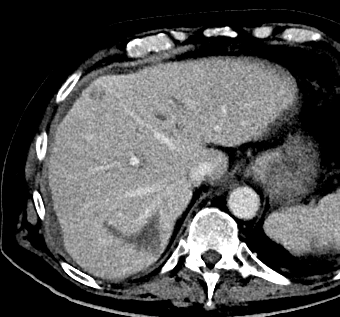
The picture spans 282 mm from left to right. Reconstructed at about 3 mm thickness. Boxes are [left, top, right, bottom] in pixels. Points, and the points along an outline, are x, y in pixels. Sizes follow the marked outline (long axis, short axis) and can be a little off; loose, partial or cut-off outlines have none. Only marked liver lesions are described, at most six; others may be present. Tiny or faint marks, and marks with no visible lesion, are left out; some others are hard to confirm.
Portal venous liver CT, axial image, narrow liver window (level 70, width 200 HU).
- Findings: This slice shows two marked liver lesions. (1) Hypoattenuating, poorly enhancing mass lesion, in the right liver lobe, posteriorly, at (149, 238). (2) Hypoattenuating lesion, in the right lobe, toward the front, at (94, 94). This slice passes near its upper end.
- Appearance: Lesion 1 is hypoattenuating to the liver parenchyma by about 50 HU (45 versus 95 HU).
- Impression: Two liver lesions in the right lobe on this slice.